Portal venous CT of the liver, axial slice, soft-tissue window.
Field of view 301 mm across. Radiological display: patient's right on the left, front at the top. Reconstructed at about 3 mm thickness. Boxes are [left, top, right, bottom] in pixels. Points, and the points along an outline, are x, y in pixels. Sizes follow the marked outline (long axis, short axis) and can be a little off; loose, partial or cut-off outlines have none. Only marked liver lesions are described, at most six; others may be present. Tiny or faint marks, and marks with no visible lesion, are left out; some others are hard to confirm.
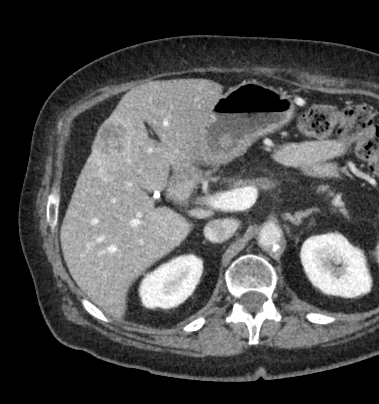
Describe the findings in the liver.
This slice shows a hypoattenuating lesion in the right liver lobe, toward the front, subcapsular, about 27 x 22 mm.
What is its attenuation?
It is hypoattenuating to the liver parenchyma by about 40 HU (75 versus 115 HU). It enhances unevenly, from about 50 to 110 HU.
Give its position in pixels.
Position: [97, 123, 125, 156].